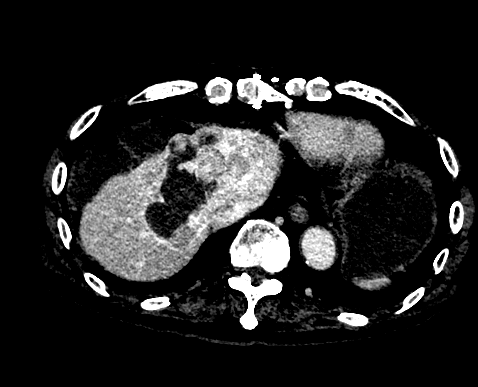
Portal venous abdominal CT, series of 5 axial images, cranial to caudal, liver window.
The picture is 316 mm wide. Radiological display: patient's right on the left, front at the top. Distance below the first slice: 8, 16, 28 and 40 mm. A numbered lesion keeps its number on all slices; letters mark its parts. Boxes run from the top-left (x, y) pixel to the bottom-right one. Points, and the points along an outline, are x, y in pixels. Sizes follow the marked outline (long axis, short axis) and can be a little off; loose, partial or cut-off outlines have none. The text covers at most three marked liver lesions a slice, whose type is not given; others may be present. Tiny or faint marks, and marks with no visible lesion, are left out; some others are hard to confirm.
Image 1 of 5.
(1) There is a large lobulated hypoattenuating lesion mainly in the right lobe. Its attenuation is about 90 HU; the adjacent liver is about 140 HU. It is partially enhancing. Position: (195, 166).
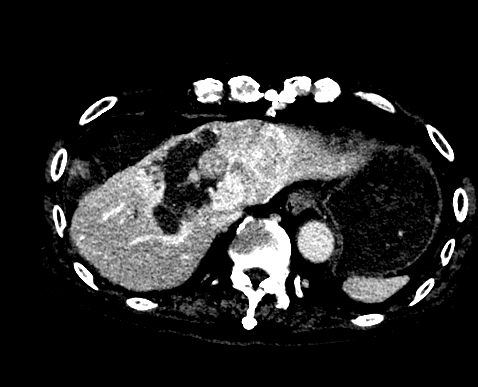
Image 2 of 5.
(1) A large lobulated heterogeneously enhancing mass lesion is seen in the liver. It enhances only in part, measuring from about 25 to 175 HU. Its outline is notched, as when neighboring lesions touch. Position: (244, 163).
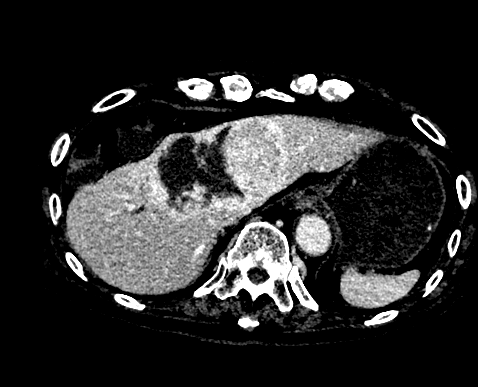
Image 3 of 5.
(1) Hypoattenuating mass in the liver, about 84 by 55 mm. It measures about 110 HU against about 140 HU in the liver around it. It enhances only in part, measuring from about 25 to 170 HU. Location on the image: (157, 120) to (281, 209).
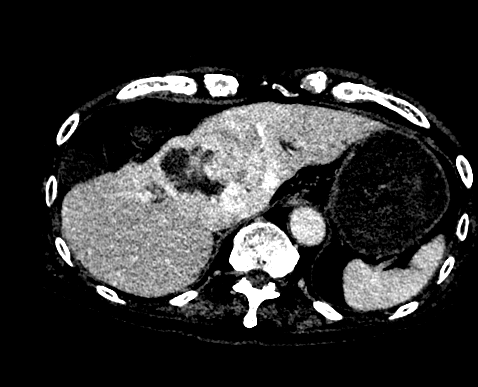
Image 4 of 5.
(1) Heterogeneously enhancing mass lesion in the liver, about 74 by 65 mm. It ranges from about 40 to 180 HU. Its bounding box is (161, 118) to (269, 215).
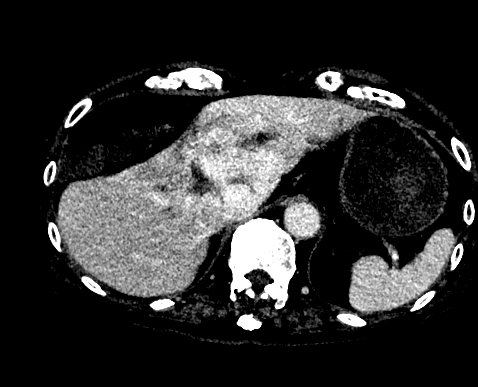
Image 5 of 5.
(1) Large lesion with heterogeneous contrast enhancement in the liver. Its values run from about 70 to 180 HU. Location on the image: (227, 171).
Conclusion: The scan holds one marked liver lesion.